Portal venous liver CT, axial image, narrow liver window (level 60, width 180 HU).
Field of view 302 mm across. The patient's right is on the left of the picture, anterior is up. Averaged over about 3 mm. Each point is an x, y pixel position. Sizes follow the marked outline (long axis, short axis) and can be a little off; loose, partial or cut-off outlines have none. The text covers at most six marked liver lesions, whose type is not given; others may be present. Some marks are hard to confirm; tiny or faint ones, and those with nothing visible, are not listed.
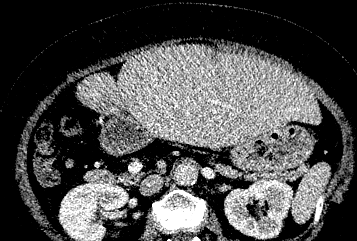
Hypoattenuating, poorly enhancing lesion in the liver. This slice passes near its lower end. It is hypoattenuating to the liver parenchyma by about 30 HU (55 versus 85 HU). Position: (213, 55).